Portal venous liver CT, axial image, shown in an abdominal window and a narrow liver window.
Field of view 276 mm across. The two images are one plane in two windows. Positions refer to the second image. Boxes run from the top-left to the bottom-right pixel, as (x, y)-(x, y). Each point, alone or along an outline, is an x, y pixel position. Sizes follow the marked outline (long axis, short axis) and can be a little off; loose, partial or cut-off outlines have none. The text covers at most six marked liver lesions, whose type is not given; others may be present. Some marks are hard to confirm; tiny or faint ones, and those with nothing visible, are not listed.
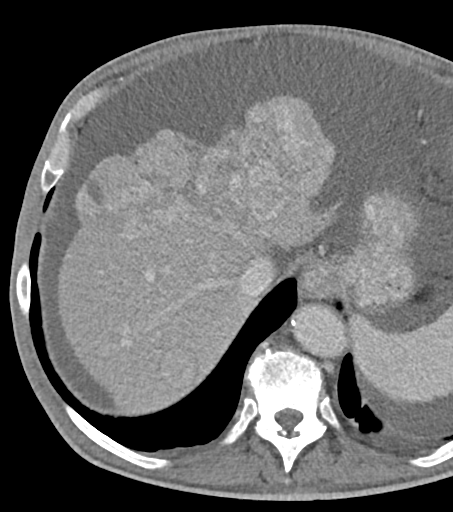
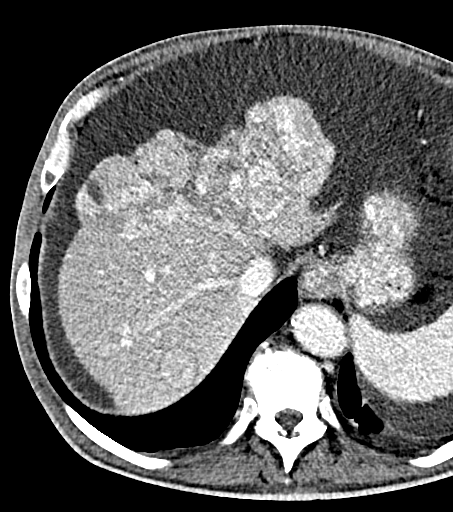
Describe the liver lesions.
This slice shows a large lobulated lesion with heterogeneous contrast enhancement in the liver.
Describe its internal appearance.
Its values run from about 45 to 110 HU. It could be a cluster of lesions or two adjacent lesions that have merged.
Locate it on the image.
Location on the image: (275, 159).